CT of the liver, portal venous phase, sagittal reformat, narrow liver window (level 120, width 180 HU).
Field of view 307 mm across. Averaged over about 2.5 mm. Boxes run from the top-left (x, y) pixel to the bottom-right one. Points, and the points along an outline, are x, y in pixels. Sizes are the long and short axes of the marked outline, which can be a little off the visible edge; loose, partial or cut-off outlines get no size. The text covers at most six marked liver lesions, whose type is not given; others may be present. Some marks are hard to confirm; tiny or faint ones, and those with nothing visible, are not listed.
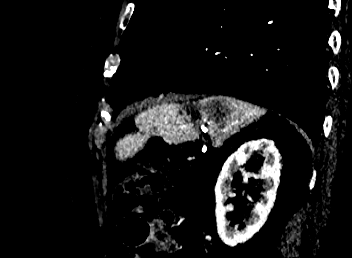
Hypoattenuating focal lesion in the liver, about 2.5 x 2.2 cm. Its attenuation is about 75 HU; the adjacent liver is about 130 HU. It lies within (203, 99) to (231, 124).